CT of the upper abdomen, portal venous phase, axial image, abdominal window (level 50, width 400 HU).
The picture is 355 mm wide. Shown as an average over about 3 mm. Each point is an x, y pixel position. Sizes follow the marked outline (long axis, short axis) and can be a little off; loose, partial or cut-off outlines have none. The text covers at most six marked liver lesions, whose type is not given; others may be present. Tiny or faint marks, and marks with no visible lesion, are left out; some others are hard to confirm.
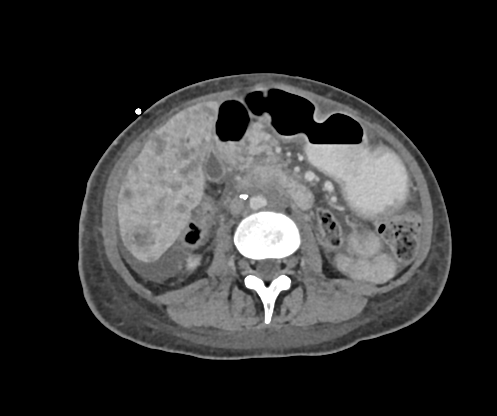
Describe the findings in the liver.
There are four marked areas on this slice; they are parts of two liver lesions. (1a) Large lobulated part with heterogeneous contrast enhancement mainly in the right lobe, at (177, 156). It is larger on the slices above. (1b) Hypoattenuating part, in the right hepatic lobe, at (141, 239). This slice passes near its lower end. (1c) Hypoattenuating part, in the right liver lobe, at (181, 207). This slice passes near its lower end. (2) 8 mm hypoattenuating lesion in the right liver lobe, at (128, 194). Lesion 2 is too small to characterize.
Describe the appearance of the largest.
Part 1a's values run from about 50 to 110 HU. It could be a cluster of lesions or two adjacent lesions that have merged.